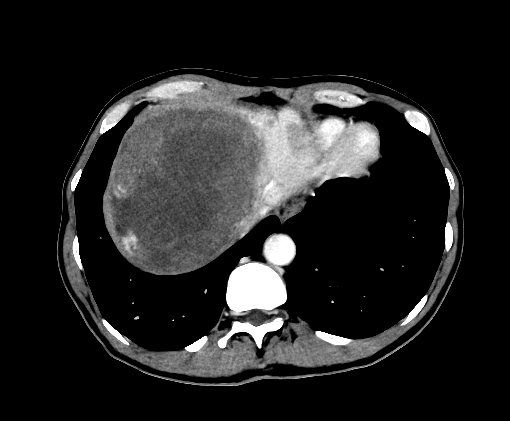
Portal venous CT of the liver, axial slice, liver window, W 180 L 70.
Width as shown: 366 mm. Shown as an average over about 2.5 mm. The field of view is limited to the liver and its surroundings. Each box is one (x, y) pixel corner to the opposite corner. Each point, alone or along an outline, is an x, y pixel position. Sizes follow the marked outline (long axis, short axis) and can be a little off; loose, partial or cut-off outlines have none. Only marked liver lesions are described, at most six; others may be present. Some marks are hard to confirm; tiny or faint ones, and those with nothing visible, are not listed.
Two marked liver lesions are seen on this slice. (1) Large poorly enhancing, hypoattenuating mass lesion, in the liver, abutting the liver capsule, at (182, 182). (2) Hypoattenuating lesion in the left lobe, at (302, 143). Lesion 1's attenuation is about 45 HU; the adjacent liver is about 110 HU.